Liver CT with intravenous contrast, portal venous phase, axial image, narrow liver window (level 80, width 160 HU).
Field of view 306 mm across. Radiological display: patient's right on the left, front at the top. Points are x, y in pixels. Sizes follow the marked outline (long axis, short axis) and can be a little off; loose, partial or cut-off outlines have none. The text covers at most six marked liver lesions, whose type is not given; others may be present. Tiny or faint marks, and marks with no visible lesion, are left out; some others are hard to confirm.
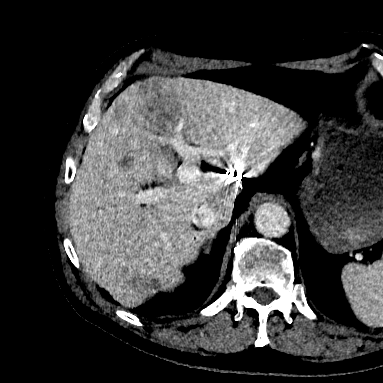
FINDINGS: This slice shows four marked liver lesions. (1) Hypoattenuating mass lesion in the liver, at (161, 116). (2) Hypoattenuating lesion, in the right hepatic lobe, toward the back, at (138, 281). (3) Slightly hypoattenuating focal lesion, in the right hepatic lobe, anteriorly, at (120, 111). (4) Hypoattenuating, poorly enhancing focal lesion, 1.3 x 1.0 cm, in the right lobe, at (126, 162). Lesion 1's attenuation is about 70 HU; the adjacent liver is about 90 HU.
IMPRESSION: Multiple liver lesions. All are hypoattenuating to the liver.